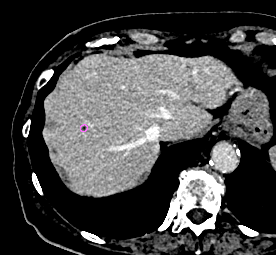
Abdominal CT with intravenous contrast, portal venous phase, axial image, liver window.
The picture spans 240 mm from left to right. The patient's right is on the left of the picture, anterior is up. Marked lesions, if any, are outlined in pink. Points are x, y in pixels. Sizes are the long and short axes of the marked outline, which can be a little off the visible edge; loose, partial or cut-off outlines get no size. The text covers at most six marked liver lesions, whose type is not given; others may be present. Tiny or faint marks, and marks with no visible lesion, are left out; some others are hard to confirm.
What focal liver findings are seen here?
A hypoattenuating lesion is seen in the right lobe; it measures about 5 mm on this slice. It is too small to characterize.